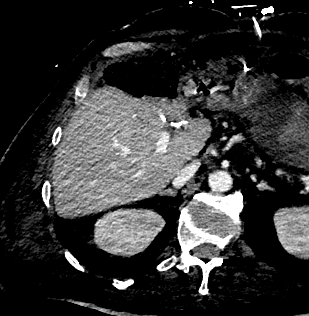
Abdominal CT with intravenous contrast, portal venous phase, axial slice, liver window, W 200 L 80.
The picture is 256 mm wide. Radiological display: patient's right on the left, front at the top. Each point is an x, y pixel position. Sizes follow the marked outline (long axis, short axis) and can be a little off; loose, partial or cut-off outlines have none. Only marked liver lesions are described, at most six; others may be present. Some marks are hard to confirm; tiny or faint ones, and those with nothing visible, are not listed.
FINDINGS: No liver lesion is outlined on this slice.